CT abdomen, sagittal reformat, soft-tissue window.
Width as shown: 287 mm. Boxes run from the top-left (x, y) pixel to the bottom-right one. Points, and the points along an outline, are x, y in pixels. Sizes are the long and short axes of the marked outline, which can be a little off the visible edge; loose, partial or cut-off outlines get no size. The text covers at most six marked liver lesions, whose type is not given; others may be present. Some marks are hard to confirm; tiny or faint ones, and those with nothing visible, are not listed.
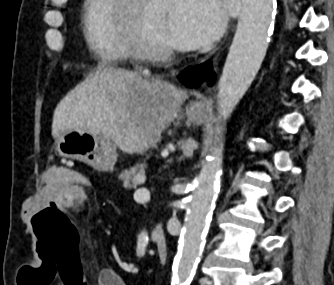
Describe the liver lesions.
There is a hypoattenuating lesion in the left lobe, subcapsular, measuring about 6.9 x 5.8 cm.
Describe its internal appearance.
It measures about 70 HU against about 105 HU in the liver around it.
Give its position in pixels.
Its edge follows 117,71 136,73 147,80 154,79 164,81 171,88 177,101 176,110 173,117 166,123 155,141 144,144 143,146 130,146 127,142 121,139 116,125 115,108 107,100 105,94 106,81.